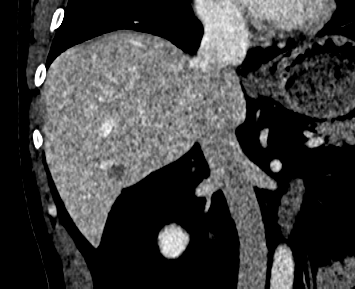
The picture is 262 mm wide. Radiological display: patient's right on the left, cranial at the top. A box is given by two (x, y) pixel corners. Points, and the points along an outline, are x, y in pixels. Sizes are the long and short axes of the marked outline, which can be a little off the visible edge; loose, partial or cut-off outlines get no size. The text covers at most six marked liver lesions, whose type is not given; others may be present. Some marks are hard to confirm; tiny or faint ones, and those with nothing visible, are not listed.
Abdominal CT with intravenous contrast, portal venous phase, coronal reformatted image, liver window, W 160 L 100.
Findings: Round hypoattenuating lesion in the right lobe, about 15 x 14 mm. It measures about 75 HU against about 105 HU in the liver around it. Its bounding box is (108, 164)-(127, 181).
Conclusion: Round hypoattenuating lesion, 1.5 cm, in the right lobe.